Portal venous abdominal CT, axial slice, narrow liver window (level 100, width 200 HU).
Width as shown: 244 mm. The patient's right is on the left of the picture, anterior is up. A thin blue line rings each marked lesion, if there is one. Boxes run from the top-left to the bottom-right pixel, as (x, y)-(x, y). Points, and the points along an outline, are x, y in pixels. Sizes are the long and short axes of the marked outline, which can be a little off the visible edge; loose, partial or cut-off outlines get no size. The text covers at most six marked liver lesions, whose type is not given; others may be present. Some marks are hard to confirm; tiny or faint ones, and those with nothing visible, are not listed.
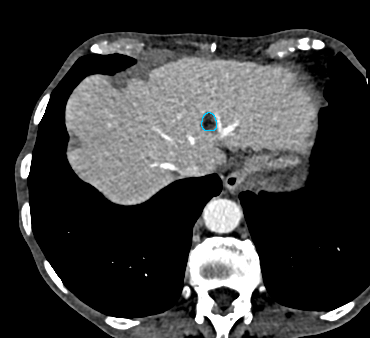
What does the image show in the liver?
A hypoattenuating lesion is seen in the left lobe; it measures about 11 x 9 mm on this slice.
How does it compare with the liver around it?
It measures about 35 HU against about 125 HU in the liver around it. Its margin is well defined.